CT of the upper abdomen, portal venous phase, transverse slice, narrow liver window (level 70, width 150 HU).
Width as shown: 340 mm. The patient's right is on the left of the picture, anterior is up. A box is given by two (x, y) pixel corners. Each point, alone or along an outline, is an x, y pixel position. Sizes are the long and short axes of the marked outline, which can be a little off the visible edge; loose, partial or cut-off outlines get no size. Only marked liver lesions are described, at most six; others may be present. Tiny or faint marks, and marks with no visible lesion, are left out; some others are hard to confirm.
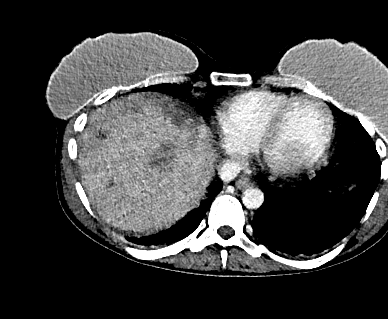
Four marked liver lesions are seen on this slice. (1) Poorly enhancing, hypoattenuating mass, in the liver, at (182, 117). This slice passes near its upper end. (2) 28 x 22 mm ovoid hypoattenuating lesion mostly in the right hepatic lobe, within (150, 143)-(177, 170). (3) 10 x 8 mm hypoattenuating lesion in the right liver lobe, within (96, 130)-(106, 138). (4) Hypoattenuating lesion, 6 mm, in the right lobe, within (108, 181)-(113, 186). At this size, lesion 4 is too small to characterize. Lesion 1 measures about 45 HU against about 80 HU in the liver around it.